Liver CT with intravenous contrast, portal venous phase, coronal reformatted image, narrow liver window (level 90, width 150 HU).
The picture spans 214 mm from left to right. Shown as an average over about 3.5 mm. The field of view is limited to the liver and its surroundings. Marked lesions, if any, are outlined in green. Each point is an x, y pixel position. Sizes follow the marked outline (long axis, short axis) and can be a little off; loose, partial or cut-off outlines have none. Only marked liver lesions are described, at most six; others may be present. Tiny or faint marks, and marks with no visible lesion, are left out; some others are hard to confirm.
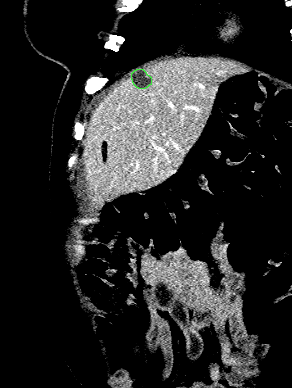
A hypoattenuating, poorly enhancing focal lesion is seen in the liver; it measures about 15 x 12 mm on this plane. It measures about 55 HU against about 115 HU in the liver around it. It is well circumscribed.